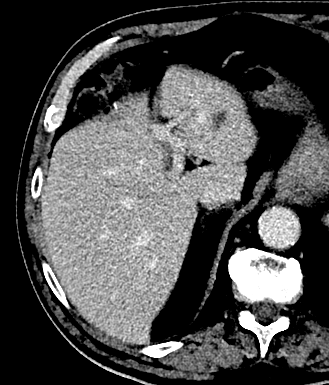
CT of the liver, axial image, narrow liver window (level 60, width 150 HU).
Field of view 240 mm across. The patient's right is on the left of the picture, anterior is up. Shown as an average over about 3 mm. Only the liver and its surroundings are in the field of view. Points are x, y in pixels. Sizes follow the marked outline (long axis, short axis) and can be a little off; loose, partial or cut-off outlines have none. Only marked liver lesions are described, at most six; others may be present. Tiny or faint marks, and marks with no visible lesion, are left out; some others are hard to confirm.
Oval hypoattenuating lesion in the left liver lobe. This slice passes near its lower end. It is hypoattenuating to the liver parenchyma by about 50 HU (35 versus 85 HU). Position: (219, 118).